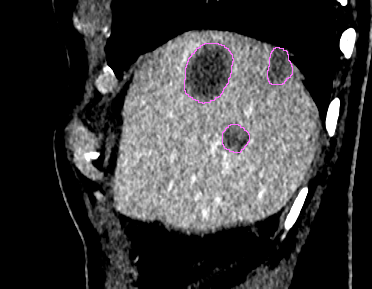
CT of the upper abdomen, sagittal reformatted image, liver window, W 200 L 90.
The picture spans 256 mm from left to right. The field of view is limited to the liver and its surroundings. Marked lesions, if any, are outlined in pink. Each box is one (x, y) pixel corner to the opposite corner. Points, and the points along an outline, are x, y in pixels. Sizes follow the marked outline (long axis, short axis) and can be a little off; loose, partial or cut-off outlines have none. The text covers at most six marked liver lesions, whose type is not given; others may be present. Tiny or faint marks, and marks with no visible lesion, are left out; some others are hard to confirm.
Three focal liver lesions are marked on this plane. (1) Ovoid hypoattenuating mass, 4.2 x 3.1 cm, in the right lobe, at (207, 73). (2) Hypoattenuating lesion, 2.5 x 1.6 cm, in the right liver lobe, posteriorly, subcapsular, at (280, 68). (3) 1.9 x 1.8 cm rounded hypoattenuating lesion in the right lobe, at (235, 138). Lesion 1 is hypoattenuating to the liver parenchyma by about 75 HU (40 versus 115 HU). It is heterogeneous, ranging from about 15 to 70 HU.